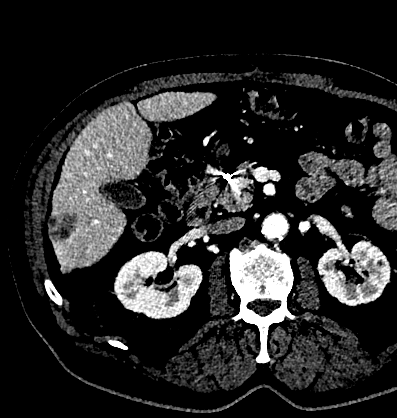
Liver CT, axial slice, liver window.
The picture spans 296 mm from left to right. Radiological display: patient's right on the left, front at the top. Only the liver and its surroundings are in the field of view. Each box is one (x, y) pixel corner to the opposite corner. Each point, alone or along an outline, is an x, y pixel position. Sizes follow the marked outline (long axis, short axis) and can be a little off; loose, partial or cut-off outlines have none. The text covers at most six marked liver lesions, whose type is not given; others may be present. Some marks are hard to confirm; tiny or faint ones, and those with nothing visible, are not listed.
FINDINGS: There is a hypoattenuating lesion in the right hepatic lobe. This slice passes near its lower end. Its attenuation is about 60 HU; the adjacent liver is about 105 HU. Position: (61, 227).
Impression: Hypoattenuating lesion in the right hepatic lobe on this slice.